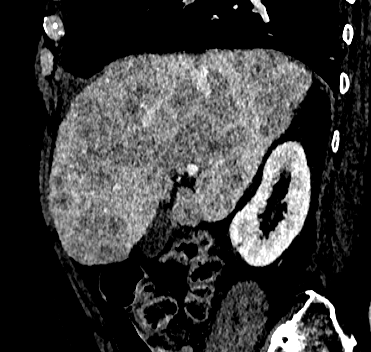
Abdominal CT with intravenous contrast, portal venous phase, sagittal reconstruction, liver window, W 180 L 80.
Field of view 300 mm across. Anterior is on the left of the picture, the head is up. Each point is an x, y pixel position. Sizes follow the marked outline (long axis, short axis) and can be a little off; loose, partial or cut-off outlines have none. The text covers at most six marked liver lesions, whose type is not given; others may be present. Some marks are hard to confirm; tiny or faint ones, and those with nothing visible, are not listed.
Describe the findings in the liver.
One marked liver lesion appears as five separate parts on this plane. (1a) Large hypoattenuating part in the liver, at (99, 138). (1b) Large hypoattenuating part, in the right liver lobe, at (273, 90). (1c) Slightly hypoattenuating part, in the liver, at (153, 177). (1d) Hypoattenuating, poorly enhancing part in the right liver lobe, at (187, 211). (1e) 9 mm hypoattenuating part in the right hepatic lobe, subcapsular, at (196, 58).
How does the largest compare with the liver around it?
Part 1a measures about 75 HU against about 95 HU in the liver around it. It may consist of adjoining lesions.